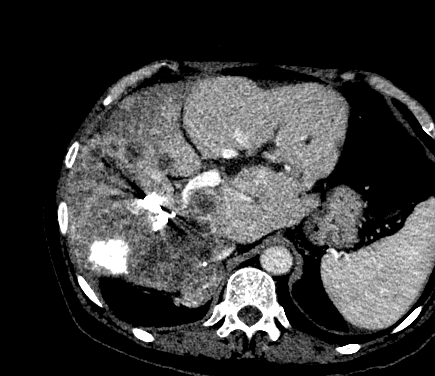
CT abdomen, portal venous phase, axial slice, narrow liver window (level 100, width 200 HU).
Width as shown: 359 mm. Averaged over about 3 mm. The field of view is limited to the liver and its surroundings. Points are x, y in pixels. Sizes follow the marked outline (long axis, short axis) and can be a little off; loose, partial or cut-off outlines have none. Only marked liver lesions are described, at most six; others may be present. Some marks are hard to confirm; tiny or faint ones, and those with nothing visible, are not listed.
There are at least four marked areas on this slice; they are parts of at least three liver lesions. (1a) Large lobulated heterogeneous part, mainly in the right lobe, at (125, 226). (1b) Rounded hypoattenuating part, 2.0 x 1.8 cm, mostly in the right hepatic lobe, at (134, 151). (2) 1.5 x 1.4 cm rounded poorly enhancing, hypoattenuating lesion in the liver, at (164, 162). (3) Hypoattenuating lesion in the left hepatic lobe, at (298, 174). This slice passes near its upper end. Part 1a could be a cluster of lesions or two adjacent lesions that have merged. It contains markedly hyperattenuating material (over 500 HU).